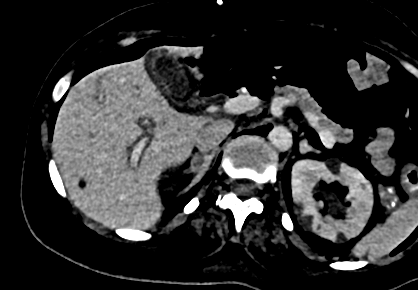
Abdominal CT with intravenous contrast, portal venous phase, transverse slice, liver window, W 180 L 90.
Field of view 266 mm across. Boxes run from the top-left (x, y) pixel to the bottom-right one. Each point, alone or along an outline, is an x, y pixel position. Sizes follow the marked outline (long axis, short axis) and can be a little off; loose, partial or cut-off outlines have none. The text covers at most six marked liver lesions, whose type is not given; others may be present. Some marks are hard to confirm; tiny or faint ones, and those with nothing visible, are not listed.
A hypoattenuating focal lesion is seen in the right lobe; it measures about 6 mm on this slice. It is too small to characterize. Its bounding box is (78, 179) to (86, 188).